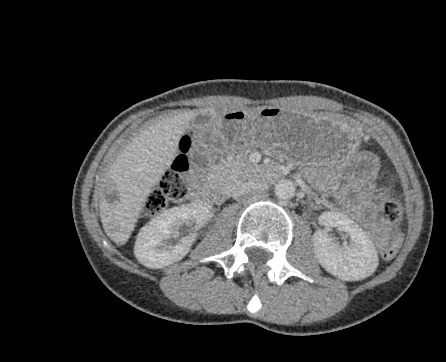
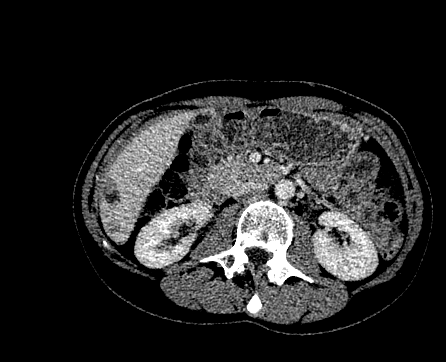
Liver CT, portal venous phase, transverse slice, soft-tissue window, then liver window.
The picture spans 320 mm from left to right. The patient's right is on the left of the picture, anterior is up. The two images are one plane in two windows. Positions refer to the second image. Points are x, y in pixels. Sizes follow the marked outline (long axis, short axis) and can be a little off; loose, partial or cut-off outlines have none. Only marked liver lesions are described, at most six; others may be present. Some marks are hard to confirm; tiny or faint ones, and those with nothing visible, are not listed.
Two marked liver lesions are seen on this slice. (1) Hypoattenuating, poorly enhancing focal lesion, 16 by 12 mm, in the right hepatic lobe, at (109, 192). (2) Hypoattenuating lesion, in the right lobe, toward the back, at (113, 227). This slice passes near its upper end. Lesion 1 is hypoattenuating to the liver parenchyma by about 50 HU (45 versus 95 HU).